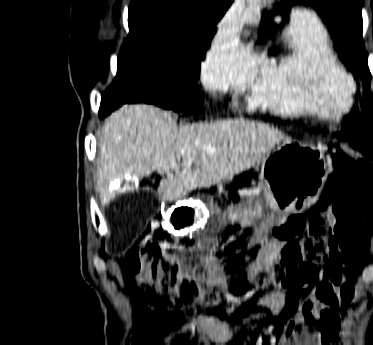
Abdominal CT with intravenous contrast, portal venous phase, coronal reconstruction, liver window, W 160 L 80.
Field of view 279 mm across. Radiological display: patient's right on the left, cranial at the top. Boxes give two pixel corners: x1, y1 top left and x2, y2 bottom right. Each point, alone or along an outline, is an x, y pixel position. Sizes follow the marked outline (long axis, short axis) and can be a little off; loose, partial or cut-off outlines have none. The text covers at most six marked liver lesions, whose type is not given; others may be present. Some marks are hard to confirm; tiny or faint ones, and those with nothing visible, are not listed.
This plane shows two marked liver lesions. (1) Almost isoattenuating focal lesion in the right liver lobe, at (124, 184). (2) Hypoattenuating lesion, in the liver, at (194, 165). This plane passes near its edge. Lesion 1's attenuation is about 105 HU; the adjacent liver is about 100 HU.